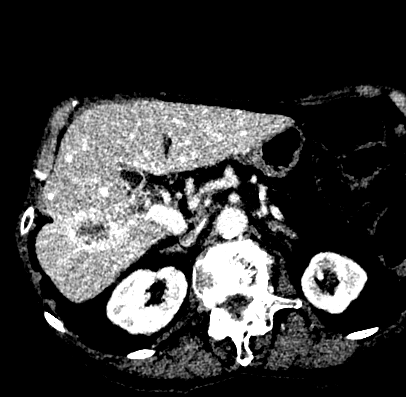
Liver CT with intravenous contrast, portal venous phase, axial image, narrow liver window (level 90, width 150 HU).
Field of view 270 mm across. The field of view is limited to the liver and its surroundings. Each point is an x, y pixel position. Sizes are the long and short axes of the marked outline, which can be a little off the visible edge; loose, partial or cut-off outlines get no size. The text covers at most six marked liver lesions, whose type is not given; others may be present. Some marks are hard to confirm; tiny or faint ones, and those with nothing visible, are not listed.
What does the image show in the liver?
Hypoattenuating lesion in the right liver lobe, about 2.1 x 1.5 cm.